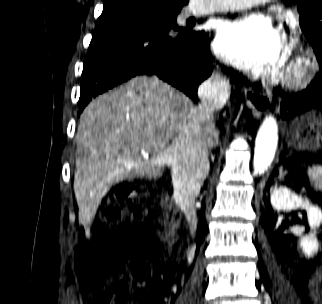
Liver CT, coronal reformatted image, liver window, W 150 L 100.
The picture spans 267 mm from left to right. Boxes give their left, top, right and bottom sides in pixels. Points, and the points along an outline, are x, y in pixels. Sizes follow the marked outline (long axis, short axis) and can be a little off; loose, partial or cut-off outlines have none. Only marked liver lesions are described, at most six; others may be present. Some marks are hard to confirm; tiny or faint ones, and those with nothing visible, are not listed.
There is a slightly hypoattenuating lesion in the right hepatic lobe. Its attenuation is about 95 HU; the adjacent liver is about 110 HU. It lies at (182, 106).